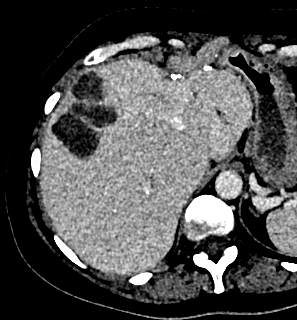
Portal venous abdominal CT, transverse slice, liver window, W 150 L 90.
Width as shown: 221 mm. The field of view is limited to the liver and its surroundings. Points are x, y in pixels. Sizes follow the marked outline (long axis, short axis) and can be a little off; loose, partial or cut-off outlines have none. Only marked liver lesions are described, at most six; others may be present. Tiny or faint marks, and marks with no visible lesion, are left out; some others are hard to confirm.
Findings: This slice shows a lobulated hypoattenuating lesion in the right hepatic lobe, about 64 x 39 mm overall. Its attenuation is about 35 HU; the adjacent liver is about 110 HU. It enhances only in part, measuring from about 15 to 80 HU. It could be a cluster of lesions or two adjacent lesions that have merged. Its margin is well defined.
Conclusion: Lobulated hypoattenuating lesion in the right hepatic lobe, up to 6.4 cm here.